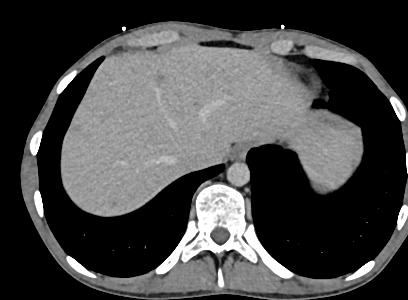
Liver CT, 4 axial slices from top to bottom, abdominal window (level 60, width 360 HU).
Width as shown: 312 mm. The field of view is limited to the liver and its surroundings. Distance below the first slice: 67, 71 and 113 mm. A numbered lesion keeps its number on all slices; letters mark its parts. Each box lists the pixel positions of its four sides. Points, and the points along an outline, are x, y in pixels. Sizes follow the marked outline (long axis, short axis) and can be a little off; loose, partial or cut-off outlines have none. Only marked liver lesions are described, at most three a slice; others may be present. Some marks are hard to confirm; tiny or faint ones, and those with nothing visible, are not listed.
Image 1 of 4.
Two marked liver lesions are seen on this slice. (1) 0.8 cm hypoattenuating focal lesion in the liver, within left=155, top=74, right=164, bottom=83. (2) Hypoattenuating lesion, 0.6 cm, in the right liver lobe, within left=73, top=125, right=80, bottom=131. Both are too small to characterize.
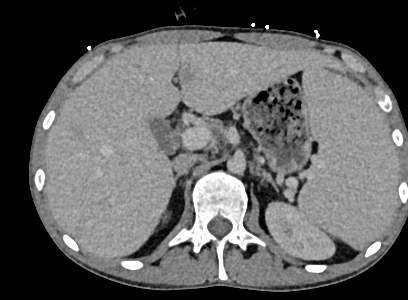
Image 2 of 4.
Two focal liver lesions are marked on this slice. (3) Round hypoattenuating lesion, 1.2 x 1.2 cm, in the liver, within left=180, top=67, right=195, bottom=82. (4) Ovoid hypoattenuating lesion, 1.2 x 0.8 cm, in the right liver lobe, within left=70, top=124, right=82, bottom=136. Lesion 3 is hypoattenuating to the liver parenchyma by about 30 HU (65 versus 95 HU).
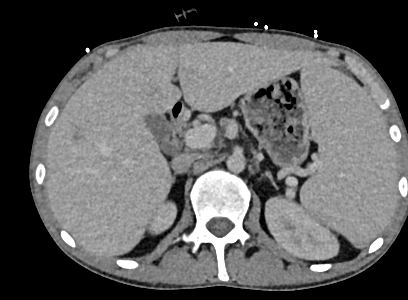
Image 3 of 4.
(4) There is a hypoattenuating lesion in the right hepatic lobe, measuring about 1.3 x 1.1 cm. It measures about 75 HU against about 100 HU in the liver around it. Position: left=69, top=124, right=83, bottom=140.
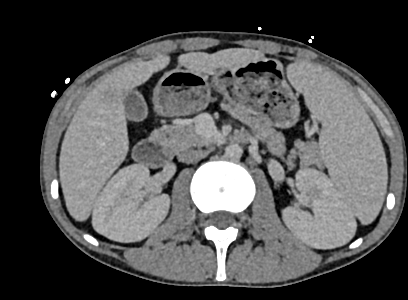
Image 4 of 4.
(5) This slice shows a hypoattenuating lesion in the right liver lobe, anteriorly, about 1.4 x 1.2 cm. It is hypoattenuating to the liver parenchyma by about 20 HU (75 versus 95 HU). Position: left=101, top=88, right=118, bottom=103.
Summary: These slices show five marked liver lesions. The largest has a longest axial diameter of 15 mm over all slices, spans 16 mm from top to bottom and holds about 1.2 mL.